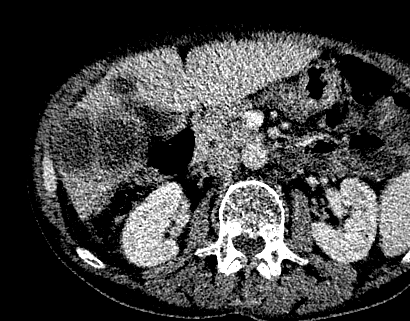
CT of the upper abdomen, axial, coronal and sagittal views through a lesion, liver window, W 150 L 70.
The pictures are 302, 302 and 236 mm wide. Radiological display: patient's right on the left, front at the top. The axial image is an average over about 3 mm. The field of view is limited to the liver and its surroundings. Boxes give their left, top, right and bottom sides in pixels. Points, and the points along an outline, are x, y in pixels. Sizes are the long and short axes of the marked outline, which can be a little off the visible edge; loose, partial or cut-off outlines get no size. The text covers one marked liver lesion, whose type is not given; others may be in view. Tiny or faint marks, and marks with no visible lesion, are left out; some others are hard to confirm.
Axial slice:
Round hypoattenuating lesion in the right liver lobe, anteriorly, about 21 by 18 mm. It measures about 35 HU against about 80 HU in the liver around it. Its outline runs through (118, 74) (129, 74) (135, 78) (136, 89) (134, 93) (128, 98) (115, 94) (109, 88) (110, 78).
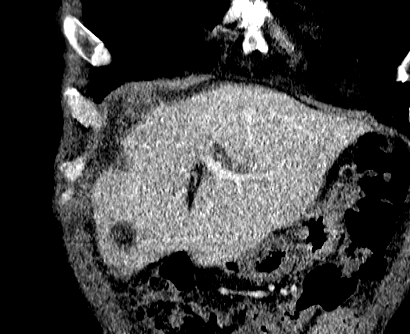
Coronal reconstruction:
24 by 21 mm. Its outline runs through (118, 221) (127, 221) (128, 223) (133, 225) (136, 231) (135, 244) (128, 252) (124, 252) (123, 250) (119, 249) (109, 239) (110, 227).
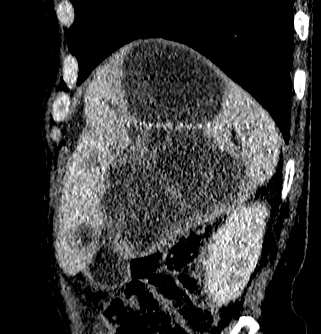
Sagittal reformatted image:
20 by 17 mm. Outline: (81, 224) (90, 225) (93, 228) (96, 236) (96, 241) (88, 248) (84, 249) (78, 248) (75, 238) (75, 231).
Summary: The lesion has a longest axial diameter of 21 mm over all slices, spans 23 mm from top to bottom and holds about 4.7 mL.